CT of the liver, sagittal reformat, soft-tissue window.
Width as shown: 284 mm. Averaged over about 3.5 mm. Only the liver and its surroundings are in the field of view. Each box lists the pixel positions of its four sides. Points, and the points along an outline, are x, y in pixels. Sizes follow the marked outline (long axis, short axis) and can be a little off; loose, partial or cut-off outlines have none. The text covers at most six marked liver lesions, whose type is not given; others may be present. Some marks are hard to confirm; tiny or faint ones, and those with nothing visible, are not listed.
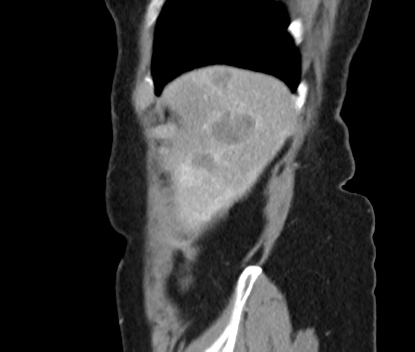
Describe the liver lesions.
This plane shows at least three marked liver lesions. (1) Oval hypoattenuating mass lesion, 31 by 23 mm, in the right hepatic lobe, within left=212, top=112, right=254, bottom=145. (2) Ovoid hypoattenuating focal lesion, in the right lobe, at (201, 160). Only its margin lies in this plane. (3) 15 by 13 mm round hypoattenuating lesion in the right hepatic lobe, within left=211, top=70, right=231, bottom=87.
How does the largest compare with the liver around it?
Lesion 1's attenuation is about 60 HU; the adjacent liver is about 95 HU.